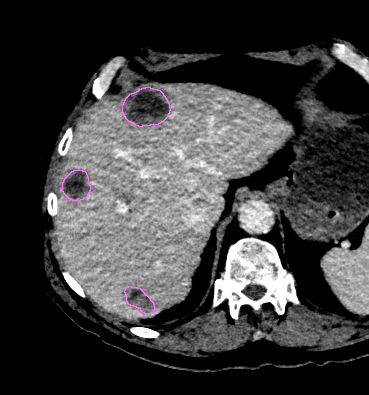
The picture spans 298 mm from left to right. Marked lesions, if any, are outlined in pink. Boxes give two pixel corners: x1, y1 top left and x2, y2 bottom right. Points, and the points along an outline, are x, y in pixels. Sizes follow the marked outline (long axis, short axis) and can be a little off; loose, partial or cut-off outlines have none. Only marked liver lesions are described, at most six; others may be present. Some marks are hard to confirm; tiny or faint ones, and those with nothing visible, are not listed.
CT of the liver, portal venous phase, axial slice, liver window.
Three focal liver lesions are marked on this slice. (1) Hypoattenuating lesion, 3.8 x 3.0 cm, in the liver, at (148, 106). (2) Hypoattenuating lesion, 2.4 x 2.2 cm, in the right liver lobe, at (76, 186). (3) Poorly enhancing, hypoattenuating lesion, 2.8 x 1.4 cm, in the right hepatic lobe, posteriorly, at (136, 297). Lesion 1's attenuation is about 25 HU; the adjacent liver is about 80 HU.